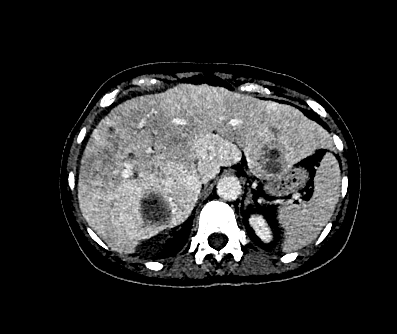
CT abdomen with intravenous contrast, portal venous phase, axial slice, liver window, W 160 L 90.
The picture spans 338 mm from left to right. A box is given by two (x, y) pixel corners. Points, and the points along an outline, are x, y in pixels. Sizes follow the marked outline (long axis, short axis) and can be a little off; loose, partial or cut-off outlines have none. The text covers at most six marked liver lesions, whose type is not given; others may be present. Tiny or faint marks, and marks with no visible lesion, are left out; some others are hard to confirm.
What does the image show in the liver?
At least five marked liver lesions are seen on this slice. (1) Hypoattenuating, poorly enhancing lesion, 31 by 26 mm, in the right lobe, posteriorly, within (140, 192)-(170, 225). (2) 28 by 26 mm rounded hypoattenuating lesion in the liver, within (256, 141)-(285, 173). (3) Hypoattenuating focal lesion, 8 by 6 mm, in the left lobe, within (271, 128)-(278, 136). (4) 6 mm hypoattenuating lesion in the right liver lobe, within (128, 153)-(134, 159). (5) 5 mm hypoattenuating lesion in the right liver lobe, within (109, 127)-(113, 132). Lesions 4 and 5 are too small to characterize.
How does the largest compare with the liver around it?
Lesion 1 is hypoattenuating to the liver parenchyma by about 70 HU (50 versus 120 HU).